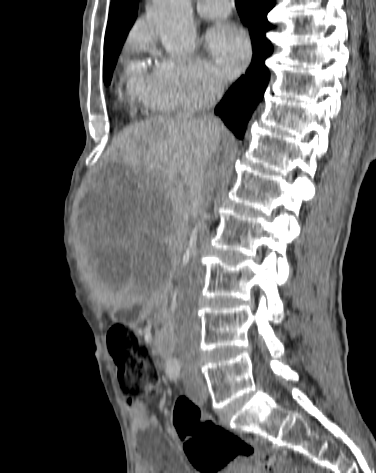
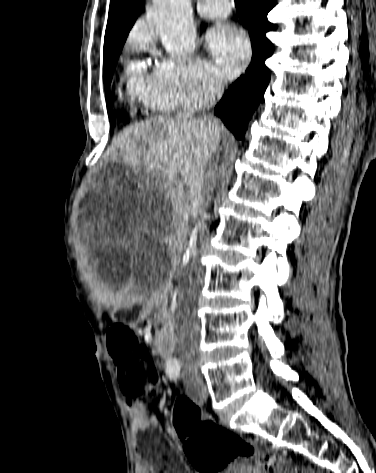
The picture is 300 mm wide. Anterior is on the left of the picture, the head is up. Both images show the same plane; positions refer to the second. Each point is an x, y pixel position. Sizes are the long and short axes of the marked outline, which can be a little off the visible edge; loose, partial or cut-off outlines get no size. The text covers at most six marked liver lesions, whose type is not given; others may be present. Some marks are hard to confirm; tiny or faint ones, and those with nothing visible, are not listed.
Liver CT, portal venous phase, sagittal reformatted image, shown in an abdominal window and a narrow liver window.
This plane shows at least two marked areas that join into one lesion outside it. (1a) Large poorly enhancing, hypoattenuating part, mostly in the left hepatic lobe, at (125, 219). (1b) Lobulated slightly hypoattenuating part in the left liver lobe, at (154, 130). Part 1a is hypoattenuating to the liver parenchyma by about 40 HU (45 versus 85 HU).